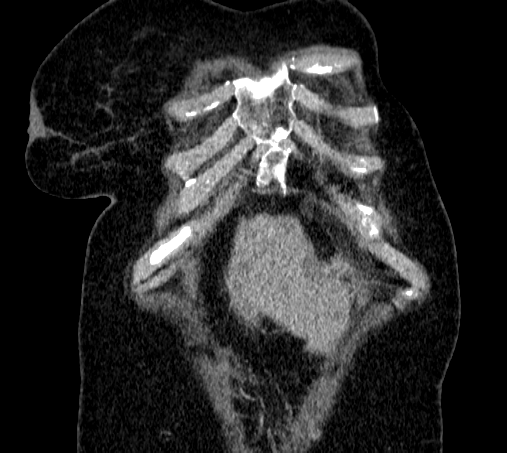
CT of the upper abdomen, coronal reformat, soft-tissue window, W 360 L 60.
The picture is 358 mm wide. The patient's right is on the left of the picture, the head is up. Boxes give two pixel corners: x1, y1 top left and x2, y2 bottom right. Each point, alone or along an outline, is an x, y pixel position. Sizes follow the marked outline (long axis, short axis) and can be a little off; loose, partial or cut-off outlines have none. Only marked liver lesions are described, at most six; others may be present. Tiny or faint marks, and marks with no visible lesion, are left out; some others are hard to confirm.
{"findings": "At least two marked liver lesions are seen on this plane. (1) Hypoattenuating lesion in the left liver lobe, at (310, 271). (2) Hypoattenuating focal lesion in the left lobe, at (246, 265).", "appearance": "Lesion 1 measures about 50 HU against about 80 HU in the liver around it.", "impression": "Multiple liver lesions in the left lobe."}